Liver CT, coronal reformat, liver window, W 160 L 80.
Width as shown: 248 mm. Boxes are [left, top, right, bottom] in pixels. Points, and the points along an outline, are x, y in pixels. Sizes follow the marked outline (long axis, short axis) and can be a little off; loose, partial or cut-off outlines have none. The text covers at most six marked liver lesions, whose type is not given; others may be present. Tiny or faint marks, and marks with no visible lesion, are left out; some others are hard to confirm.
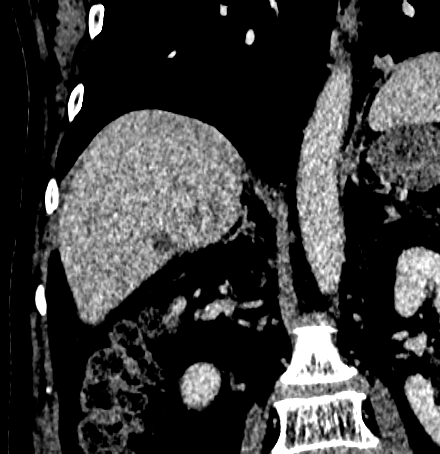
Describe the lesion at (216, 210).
Slightly hypoattenuating focal lesion in the right lobe. Only its margin lies in this plane. It is hypoattenuating to the liver parenchyma by about 15 HU (70 versus 85 HU).
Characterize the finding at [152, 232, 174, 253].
Rounded hypoattenuating lesion in the right liver lobe, about 1.3 x 1.2 cm. It is hypoattenuating to the liver parenchyma by about 45 HU (45 versus 90 HU).